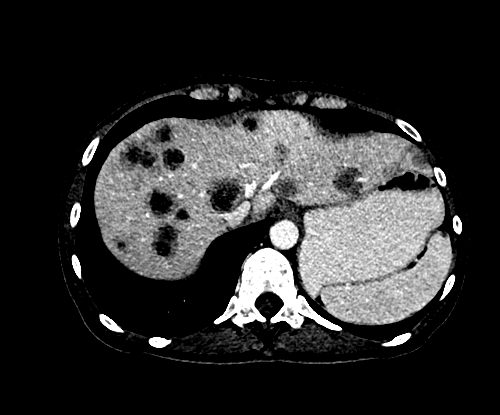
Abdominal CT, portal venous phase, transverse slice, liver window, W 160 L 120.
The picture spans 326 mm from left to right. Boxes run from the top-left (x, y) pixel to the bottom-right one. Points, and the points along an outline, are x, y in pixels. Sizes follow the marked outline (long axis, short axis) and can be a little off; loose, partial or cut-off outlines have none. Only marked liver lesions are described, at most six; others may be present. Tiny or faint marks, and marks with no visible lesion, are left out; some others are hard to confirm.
Findings: This slice shows 11 marked liver lesions. (1) Hypoattenuating lesion mainly in the right lobe, at (155, 150). (2) Rounded hypoattenuating lesion, 25 by 22 mm, in the liver, within (208, 178) to (243, 211). (3) 29 by 17 mm hypoattenuating, poorly enhancing lesion in the right lobe, within (149, 190) to (188, 220). (4) 22 by 17 mm oval poorly enhancing, hypoattenuating lesion in the right hepatic lobe, within (152, 224) to (178, 256). (5) Rounded hypoattenuating lesion, 22 by 19 mm, in the liver, within (333, 167) to (362, 197). (6) Hypoattenuating lesion, 15 by 10 mm, in the left hepatic lobe, within (406, 147) to (426, 165). Lesion 1's attenuation is about 75 HU; the adjacent liver is about 135 HU. It enhances only in part.
Summary: 11 liver lesions in both lobes on this slice. All are hypoattenuating to the liver.